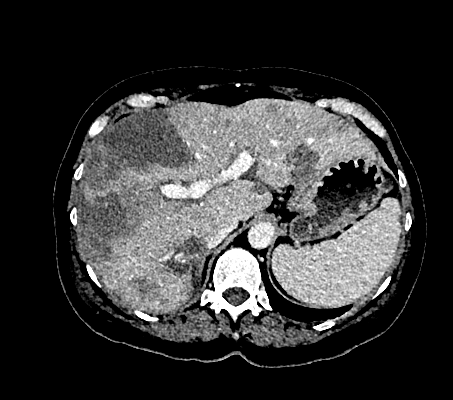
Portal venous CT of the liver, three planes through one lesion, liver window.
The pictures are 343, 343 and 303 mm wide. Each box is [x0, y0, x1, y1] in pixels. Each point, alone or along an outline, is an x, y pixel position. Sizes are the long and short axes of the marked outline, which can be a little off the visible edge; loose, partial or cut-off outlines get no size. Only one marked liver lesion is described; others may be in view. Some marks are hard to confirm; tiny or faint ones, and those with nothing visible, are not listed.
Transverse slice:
There is an oval hypoattenuating, poorly enhancing mass in the left hepatic lobe, measuring about 30 by 23 mm. It measures about 50 HU against about 80 HU in the liver around it. Location on the image: [288, 144, 318, 182].
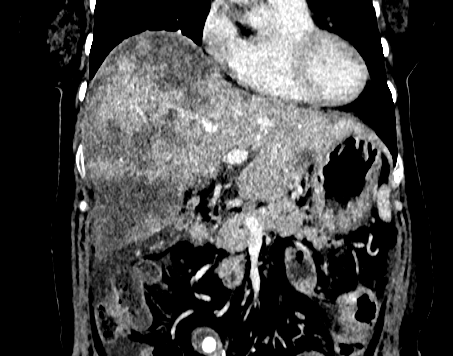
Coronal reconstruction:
It lies at (302, 157).
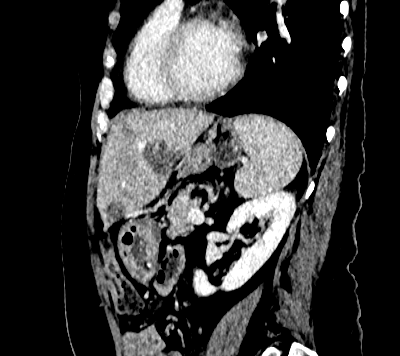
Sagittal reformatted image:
30 by 25 mm. Location on the image: [144, 141, 182, 175].
Impression: Oval hypoattenuating, poorly enhancing mass in the left hepatic lobe.